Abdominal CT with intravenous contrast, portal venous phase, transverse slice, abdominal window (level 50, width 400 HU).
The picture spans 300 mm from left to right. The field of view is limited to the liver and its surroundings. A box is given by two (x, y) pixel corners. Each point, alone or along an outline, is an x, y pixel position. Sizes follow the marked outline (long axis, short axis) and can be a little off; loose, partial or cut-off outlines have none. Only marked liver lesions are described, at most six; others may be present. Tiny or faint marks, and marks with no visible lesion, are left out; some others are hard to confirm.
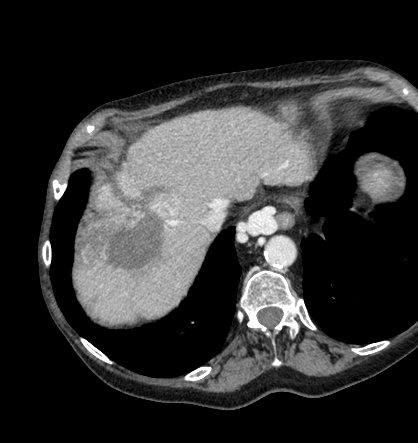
Large poorly enhancing, hypoattenuating lesion in the right hepatic lobe. Its attenuation is about 50 HU; the adjacent liver is about 115 HU. Location on the image: (137, 248).